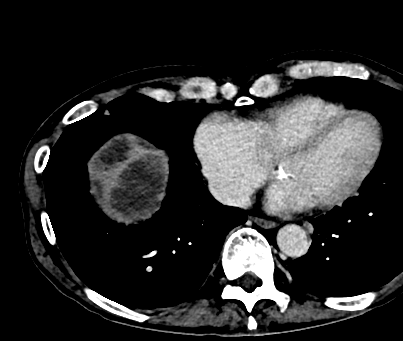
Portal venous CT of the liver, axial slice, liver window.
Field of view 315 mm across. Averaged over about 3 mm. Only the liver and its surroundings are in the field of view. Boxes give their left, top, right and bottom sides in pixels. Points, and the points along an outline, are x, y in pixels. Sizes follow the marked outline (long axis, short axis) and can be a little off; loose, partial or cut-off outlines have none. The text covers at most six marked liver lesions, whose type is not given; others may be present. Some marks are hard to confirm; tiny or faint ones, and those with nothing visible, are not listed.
- Findings: This slice shows two marked areas that join into one lesion outside it. (1a) Oval hypoattenuating, poorly enhancing part, in the right lobe, at (141, 183). It is larger on the slices below. (1b) Hypoattenuating part, in the right liver lobe, subcapsular, at (114, 153). It is larger on the slices below.
- Appearance: Part 1a measures about 35 HU against about 95 HU in the liver around it.